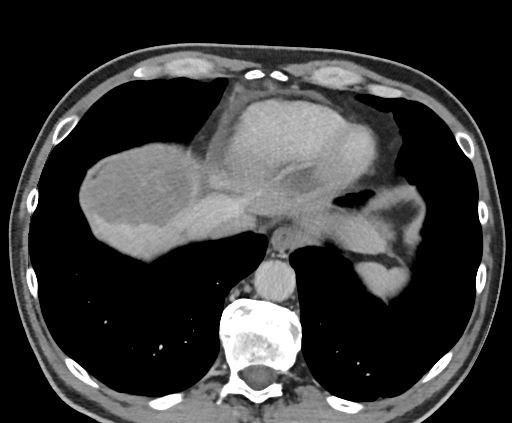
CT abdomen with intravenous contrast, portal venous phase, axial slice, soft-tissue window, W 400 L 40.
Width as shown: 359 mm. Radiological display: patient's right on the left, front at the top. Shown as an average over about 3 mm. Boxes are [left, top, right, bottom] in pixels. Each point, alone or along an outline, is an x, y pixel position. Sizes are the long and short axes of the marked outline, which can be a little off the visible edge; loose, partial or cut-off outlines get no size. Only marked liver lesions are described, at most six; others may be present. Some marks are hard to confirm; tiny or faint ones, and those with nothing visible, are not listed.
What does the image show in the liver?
There is an oval poorly enhancing, hypoattenuating mass lesion mostly in the right hepatic lobe, measuring about 7.6 x 5.4 cm.
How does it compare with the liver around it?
Its attenuation is about 55 HU; the adjacent liver is about 100 HU.
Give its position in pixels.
Outline: 156,151 178,154 192,165 194,170 194,178 192,198 190,203 163,225 153,224 145,221 130,223 121,219 109,220 99,216 91,204 91,186 100,172 109,163 118,158 132,154.